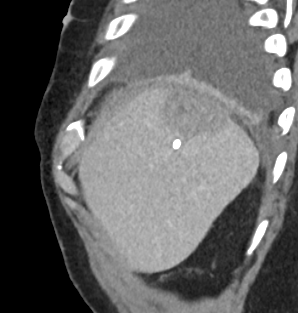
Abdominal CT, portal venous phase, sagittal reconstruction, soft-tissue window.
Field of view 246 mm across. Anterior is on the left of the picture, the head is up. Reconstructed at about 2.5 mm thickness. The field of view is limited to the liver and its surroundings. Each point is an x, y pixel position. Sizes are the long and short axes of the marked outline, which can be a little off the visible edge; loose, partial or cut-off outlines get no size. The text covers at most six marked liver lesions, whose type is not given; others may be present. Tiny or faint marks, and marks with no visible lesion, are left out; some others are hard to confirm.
Description: This plane shows an ovoid hypoattenuating lesion in the right liver lobe, about 62 by 43 mm. It is hypoattenuating to the liver parenchyma by about 35 HU (70 versus 105 HU).
IMPRESSION: Ovoid hypoattenuating lesion in the right liver lobe, 6.2 cm on this plane.